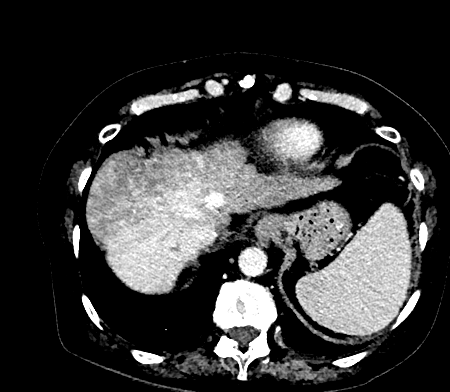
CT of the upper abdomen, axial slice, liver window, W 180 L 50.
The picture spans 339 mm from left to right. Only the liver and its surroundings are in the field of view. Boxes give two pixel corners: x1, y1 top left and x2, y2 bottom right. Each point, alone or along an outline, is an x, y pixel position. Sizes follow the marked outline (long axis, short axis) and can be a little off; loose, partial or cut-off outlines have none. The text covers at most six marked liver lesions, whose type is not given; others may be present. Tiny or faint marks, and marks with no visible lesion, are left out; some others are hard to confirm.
Findings: Large mildly hypoattenuating mass mainly in the right lobe. It is hypoattenuating to the liver parenchyma by about 10 HU (65 versus 75 HU). It could be a cluster of lesions or two adjacent lesions that have merged. Location on the image: (154, 179).
Summary: Large mildly hypoattenuating mass mainly in the right lobe.